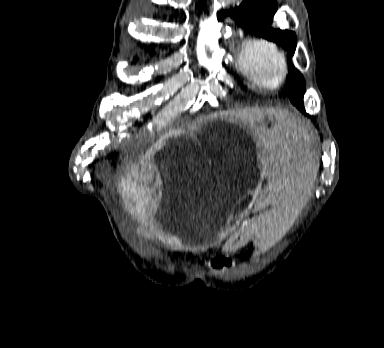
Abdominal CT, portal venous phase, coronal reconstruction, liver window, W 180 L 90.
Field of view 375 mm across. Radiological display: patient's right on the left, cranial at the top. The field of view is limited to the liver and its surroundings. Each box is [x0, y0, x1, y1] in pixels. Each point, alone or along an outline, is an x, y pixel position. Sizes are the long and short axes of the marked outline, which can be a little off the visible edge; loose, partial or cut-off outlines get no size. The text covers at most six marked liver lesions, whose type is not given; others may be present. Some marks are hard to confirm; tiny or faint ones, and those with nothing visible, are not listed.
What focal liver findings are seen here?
There is a large hypoattenuating, poorly enhancing lesion in the left hepatic lobe.
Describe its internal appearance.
It is hypoattenuating to the liver parenchyma by about 55 HU (35 versus 90 HU).
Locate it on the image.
It lies at (206, 179).